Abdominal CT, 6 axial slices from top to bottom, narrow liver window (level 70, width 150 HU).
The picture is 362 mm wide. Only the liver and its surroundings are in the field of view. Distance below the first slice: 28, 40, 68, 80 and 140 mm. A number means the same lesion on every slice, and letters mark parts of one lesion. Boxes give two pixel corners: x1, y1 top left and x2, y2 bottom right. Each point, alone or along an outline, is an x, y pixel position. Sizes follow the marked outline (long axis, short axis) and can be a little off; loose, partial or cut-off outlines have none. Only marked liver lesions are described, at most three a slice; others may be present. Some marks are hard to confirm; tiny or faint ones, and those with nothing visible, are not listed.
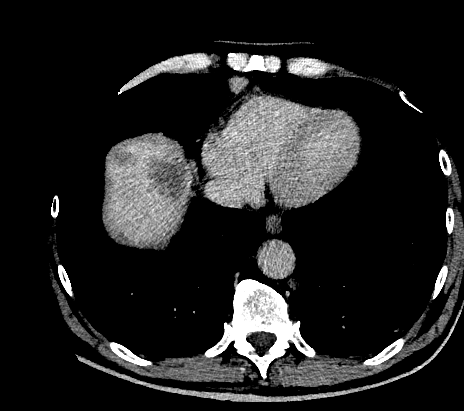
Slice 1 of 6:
(1) A large lobulated heterogeneous lesion is seen mainly in the right lobe. It is larger on the slices below. It could be a cluster of lesions or two adjacent lesions that have merged. Location on the image: (168, 174).
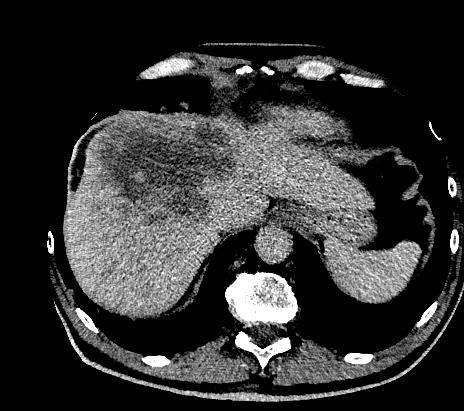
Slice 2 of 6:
(1) There is a large hypoattenuating mass mainly in the right lobe. Its attenuation is about 45 HU; the adjacent liver is about 80 HU. Position: (147, 165).
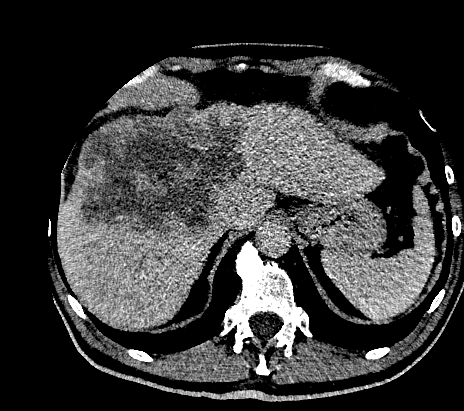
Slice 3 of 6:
(1) This slice shows a hypoattenuating lesion in the liver, about 14.6 x 10.7 cm. It is hypoattenuating to the liver parenchyma by about 35 HU (45 versus 80 HU). Location on the image: x1=81 y1=109 x2=244 y2=234.
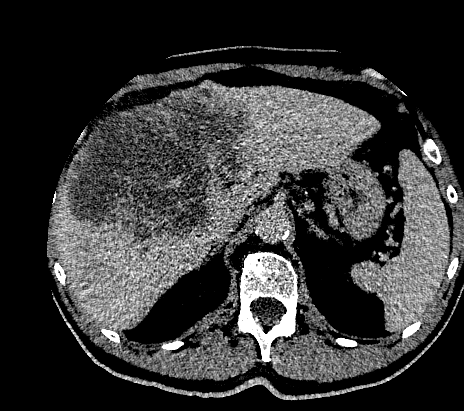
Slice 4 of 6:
(1) Hypoattenuating mass in the liver, about 15.8 x 10.8 cm. It is hypoattenuating to the liver parenchyma by about 35 HU (40 versus 75 HU). Position: x1=67 y1=88 x2=248 y2=241.
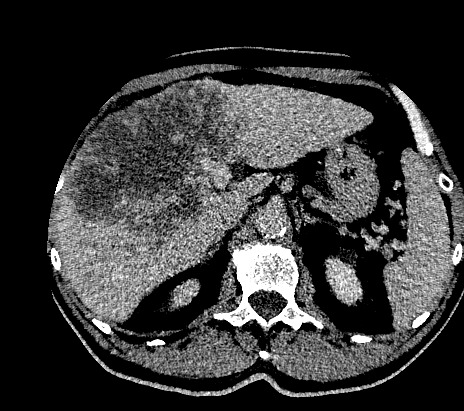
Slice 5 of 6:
(1) This slice shows a hypoattenuating mass in the liver, about 15.1 x 10.3 cm. It is hypoattenuating to the liver parenchyma by about 35 HU (40 versus 75 HU). Position: x1=66 y1=82 x2=245 y2=242.
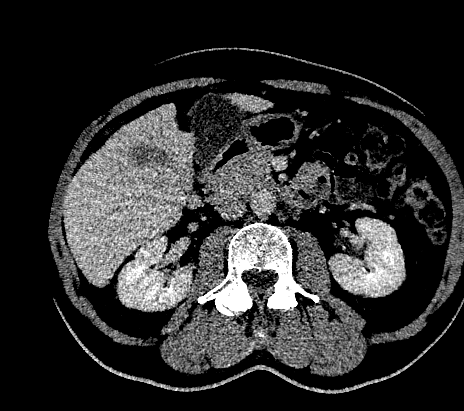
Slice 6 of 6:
(1) An ovoid hypoattenuating lesion is seen mainly in the right lobe. It is larger on the slices above. Its attenuation is about 50 HU; the adjacent liver is about 80 HU. Position: (143, 154).
Impression: One liver lesion is marked in the scan in the right lobe.